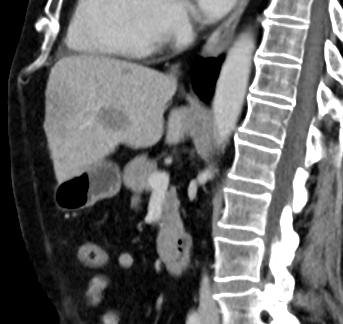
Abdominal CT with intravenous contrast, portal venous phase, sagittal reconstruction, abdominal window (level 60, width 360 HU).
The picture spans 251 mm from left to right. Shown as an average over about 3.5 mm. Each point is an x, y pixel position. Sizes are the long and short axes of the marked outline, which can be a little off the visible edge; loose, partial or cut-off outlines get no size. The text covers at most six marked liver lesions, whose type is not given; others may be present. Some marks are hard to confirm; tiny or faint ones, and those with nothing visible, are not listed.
On this image: This plane shows three marked liver lesions. (1) Lobulated hypoattenuating mass lesion in the left hepatic lobe, at (61, 102). (2) Ovoid hypoattenuating lesion, 2.6 x 1.8 cm, in the left liver lobe, at (111, 118). (3) Hypoattenuating focal lesion, 0.7 x 0.5 cm, in the left hepatic lobe, at (126, 70). At this size, lesion 3 is too small to characterize. Lesion 1's attenuation is about 80 HU; the adjacent liver is about 105 HU. It may consist of adjoining lesions.
Impression: Three liver lesions in the left lobe on this plane. All are hypoattenuating to the liver.